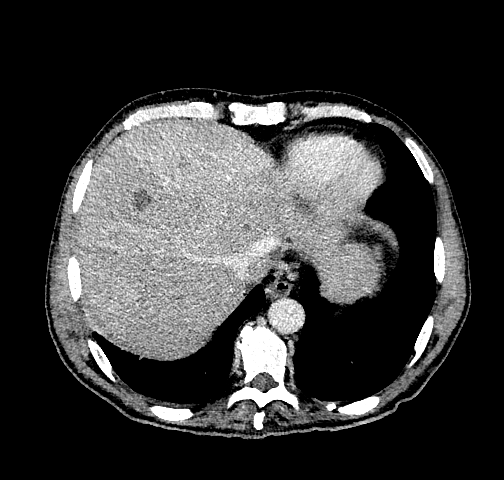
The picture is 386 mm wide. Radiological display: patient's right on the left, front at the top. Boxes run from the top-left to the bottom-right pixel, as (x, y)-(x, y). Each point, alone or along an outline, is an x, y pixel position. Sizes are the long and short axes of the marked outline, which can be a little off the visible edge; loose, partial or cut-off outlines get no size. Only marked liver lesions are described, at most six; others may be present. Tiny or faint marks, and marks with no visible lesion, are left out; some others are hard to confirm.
CT of the liver, axial image, liver window.
Findings: At least two marked liver lesions are seen on this slice. (1) Lesion, mainly in the left lobe, at (235, 232). It is larger on the slices below. (2) Rounded hypoattenuating focal lesion, 18 x 16 mm, in the right liver lobe, within (132, 189)-(152, 211).
Conclusion: Multiple liver lesions in both lobes.